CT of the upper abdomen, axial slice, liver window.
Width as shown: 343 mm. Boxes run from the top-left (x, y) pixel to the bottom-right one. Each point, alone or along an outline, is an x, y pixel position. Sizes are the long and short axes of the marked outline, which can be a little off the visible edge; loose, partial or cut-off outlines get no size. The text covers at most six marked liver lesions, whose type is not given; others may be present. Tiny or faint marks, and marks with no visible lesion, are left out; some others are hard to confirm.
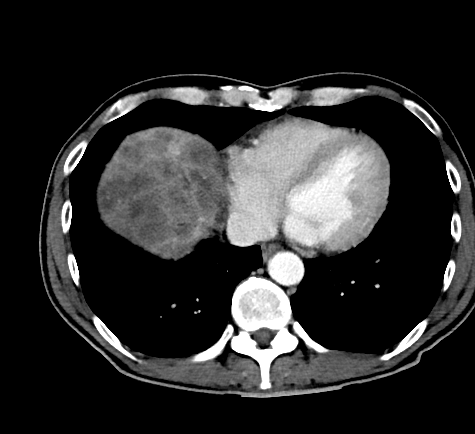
Findings: Large nearly isoattenuating mass lesion in the liver. Its attenuation is about 50 HU; the adjacent liver is about 55 HU. It lies at (164, 187).
Conclusion: Large nearly isoattenuating mass lesion in the liver.